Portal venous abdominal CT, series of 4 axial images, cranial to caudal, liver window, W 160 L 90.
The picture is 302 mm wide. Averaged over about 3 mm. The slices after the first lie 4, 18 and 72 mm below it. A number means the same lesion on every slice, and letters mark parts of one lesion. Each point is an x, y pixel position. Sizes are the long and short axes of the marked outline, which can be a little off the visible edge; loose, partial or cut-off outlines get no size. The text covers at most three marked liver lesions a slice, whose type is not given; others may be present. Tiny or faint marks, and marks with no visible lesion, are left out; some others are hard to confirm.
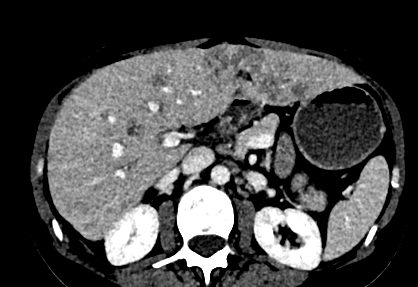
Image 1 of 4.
Five focal liver lesions are marked on this slice. (1) Hypoattenuating mass lesion, in the left hepatic lobe, subcapsular, at (218, 61). (2) Hypoattenuating lesion, in the left lobe, at (270, 84). (3) 1.1 x 1.1 cm rounded hypoattenuating lesion in the liver, at (134, 129). Lesion 1's attenuation is about 80 HU; the adjacent liver is about 100 HU. Its outline is notched, as when neighboring lesions touch.
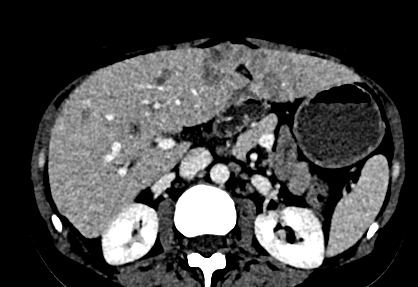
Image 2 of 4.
Five marked liver lesions are seen on this slice. (1) Lobulated slightly hypoattenuating lesion in the left lobe, abutting the liver capsule, at (217, 60). (2) Oval mildly hypoattenuating lesion, 1.7 x 1.2 cm, in the left hepatic lobe, at (271, 83). (4) 1.4 x 0.7 cm hypoattenuating lesion in the liver, at (160, 80). Lesion 1's attenuation is about 80 HU; the adjacent liver is about 95 HU. It could be a cluster of lesions or two adjacent lesions that have merged.
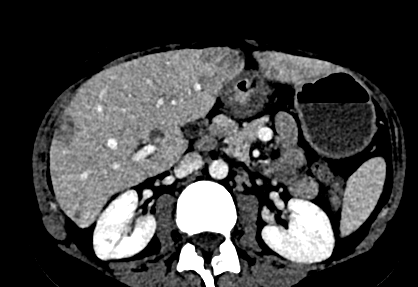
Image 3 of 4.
At least four marked liver lesions are seen on this slice. (1) 2.5 x 1.3 cm ovoid hypoattenuating focal lesion in the left liver lobe, subcapsular, at (225, 58). (5) 2.0 x 1.5 cm hypoattenuating lesion in the right liver lobe, at (64, 131). (6) Hypoattenuating, poorly enhancing lesion, 1.1 x 0.9 cm, in the liver, at (156, 134). Lesion 1 measures about 80 HU against about 100 HU in the liver around it.
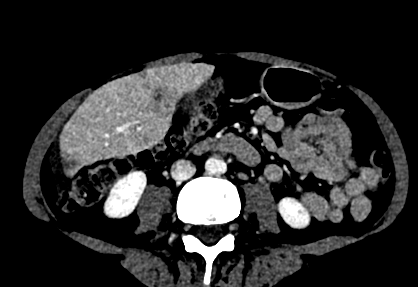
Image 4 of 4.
Two marked liver lesions are seen on this slice. (7) Mildly hypoattenuating lesion in the liver, at (162, 102). (8) 0.8 cm hypoattenuating lesion in the right liver lobe, at (70, 164). Lesion 7's attenuation is about 85 HU; the adjacent liver is about 100 HU.
Impression: The scan holds more than 15 marked liver lesions in both lobes.